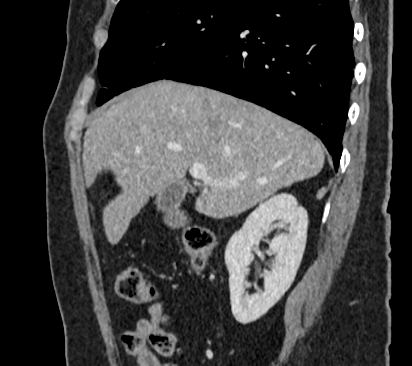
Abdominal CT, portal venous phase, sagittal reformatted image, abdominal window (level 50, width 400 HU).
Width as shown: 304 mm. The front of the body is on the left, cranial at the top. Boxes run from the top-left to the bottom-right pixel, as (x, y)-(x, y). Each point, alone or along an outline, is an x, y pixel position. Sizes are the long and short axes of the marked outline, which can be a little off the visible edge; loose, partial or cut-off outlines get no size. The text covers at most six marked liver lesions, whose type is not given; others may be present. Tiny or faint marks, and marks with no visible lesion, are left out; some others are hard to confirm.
Findings: Two focal liver lesions are marked on this plane. (1) Rounded hypoattenuating lesion, 11 by 10 mm, in the right hepatic lobe, within (208, 115)-(220, 128). (2) Hypoattenuating lesion, in the right lobe, at (207, 104). Lesion 1 measures about 60 HU against about 90 HU in the liver around it.
Conclusion: Two liver lesions in the right lobe, the largest 1.1 cm on this plane.